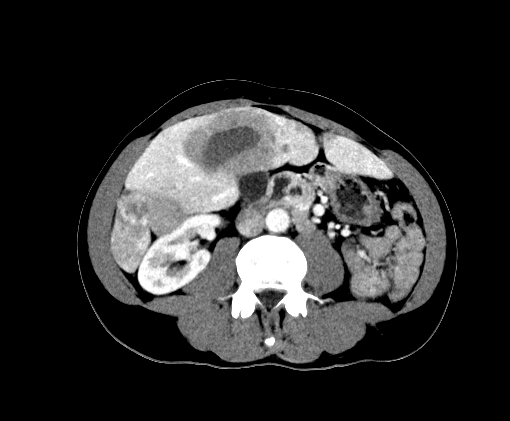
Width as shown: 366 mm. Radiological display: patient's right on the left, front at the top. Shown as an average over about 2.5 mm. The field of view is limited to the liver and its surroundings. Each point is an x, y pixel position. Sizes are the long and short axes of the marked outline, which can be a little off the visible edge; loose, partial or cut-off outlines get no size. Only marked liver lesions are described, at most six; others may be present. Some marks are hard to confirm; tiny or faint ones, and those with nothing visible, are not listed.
Portal venous CT of the liver, axial slice, liver window.
Findings: This slice shows three marked liver lesions. (1) Lesion, 67 by 44 mm, in the liver, at (253, 147). (2) Mass lesion, in the right lobe, at (140, 212). (3) 4 mm lesion in the left hepatic lobe, at (284, 148). At this size, lesion 3 is too small to characterize. Lesion 1 shows heterogeneous contrast enhancement, from about 40 to 95 HU.
Summary: Three liver lesions in both lobes on this slice.